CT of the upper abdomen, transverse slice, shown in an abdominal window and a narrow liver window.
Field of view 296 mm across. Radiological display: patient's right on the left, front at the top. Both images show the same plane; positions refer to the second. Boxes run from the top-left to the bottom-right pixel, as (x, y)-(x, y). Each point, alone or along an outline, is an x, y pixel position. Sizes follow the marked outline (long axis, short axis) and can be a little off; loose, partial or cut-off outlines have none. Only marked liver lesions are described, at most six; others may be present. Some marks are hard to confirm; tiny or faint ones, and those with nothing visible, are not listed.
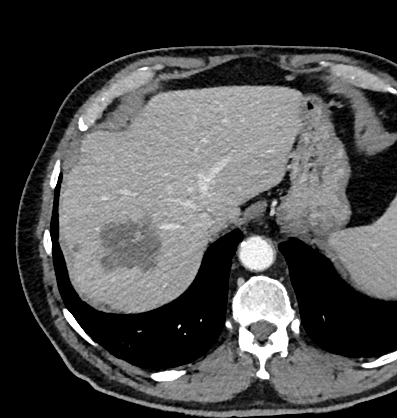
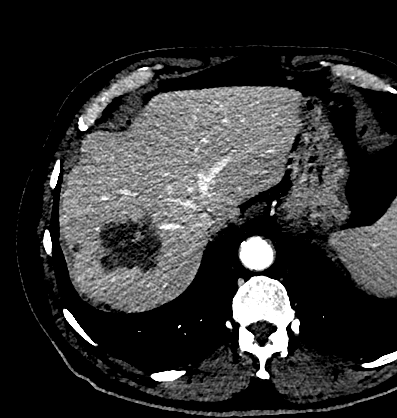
Two focal liver lesions are marked on this slice. (1) 5.2 x 5.0 cm hypoattenuating mass lesion in the right hepatic lobe, within (100, 215)-(161, 271). (2) Hypoattenuating lesion in the right lobe, at (76, 248). This slice passes near its upper end. Lesion 1 measures about 35 HU against about 95 HU in the liver around it.